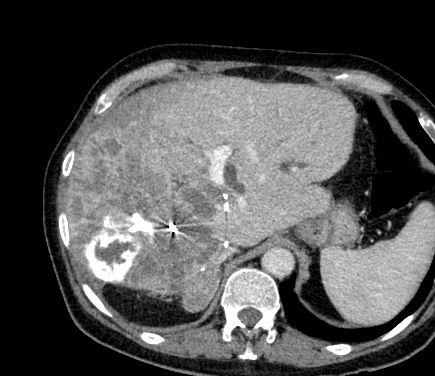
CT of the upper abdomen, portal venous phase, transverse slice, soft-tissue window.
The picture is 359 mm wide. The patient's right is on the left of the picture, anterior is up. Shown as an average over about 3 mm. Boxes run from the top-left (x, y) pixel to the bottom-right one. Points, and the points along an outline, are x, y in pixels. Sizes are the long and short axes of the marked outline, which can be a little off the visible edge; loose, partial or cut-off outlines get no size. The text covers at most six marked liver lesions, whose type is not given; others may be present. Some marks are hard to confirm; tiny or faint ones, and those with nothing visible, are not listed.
On this image: This slice shows at least two marked areas that join into one lesion outside it. (1a) Large lobulated heterogeneous part, mainly in the right lobe, at (151, 244). (1b) Hypoattenuating part, in the right lobe, at (95, 147). Part 1a's outline is notched, as when neighboring lesions touch. It contains markedly hyperattenuating material (over 300 HU) at (119, 270).